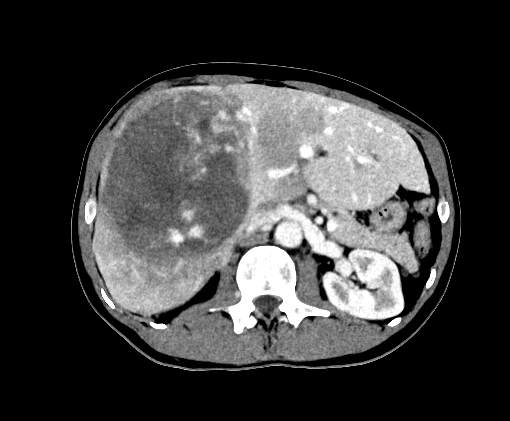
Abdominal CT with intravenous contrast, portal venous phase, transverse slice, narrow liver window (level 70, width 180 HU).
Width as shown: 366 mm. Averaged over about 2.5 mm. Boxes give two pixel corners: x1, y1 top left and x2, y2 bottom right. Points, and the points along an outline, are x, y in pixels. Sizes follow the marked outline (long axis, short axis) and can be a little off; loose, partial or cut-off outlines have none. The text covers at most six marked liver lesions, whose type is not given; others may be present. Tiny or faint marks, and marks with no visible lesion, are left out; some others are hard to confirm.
FINDINGS: At least two marked liver lesions are seen on this slice. (1) Poorly enhancing, hypoattenuating lesion, 133 x 107 mm, in the liver, outline 189,92 213,96 232,95 238,99 239,108 235,112 235,118 243,128 242,146 249,205 241,224 215,251 181,268 172,268 148,260 127,244 111,221 103,201 103,193 117,141 127,125 154,107. (2) 56 x 39 mm hypoattenuating mass in the left lobe, outline 278,102 285,102 287,108 292,114 295,114 302,108 309,105 319,109 323,114 323,128 319,132 307,135 303,138 299,146 296,159 287,167 270,167 265,165 260,158 257,147 258,122 265,111 270,106. Lesion 1 is hypoattenuating to the liver parenchyma by about 40 HU (50 versus 90 HU).
Impression: Multiple liver lesions in both lobes, up to 13.3 cm here.